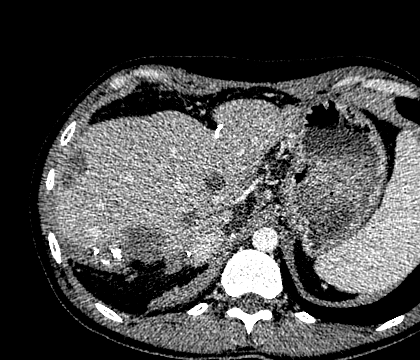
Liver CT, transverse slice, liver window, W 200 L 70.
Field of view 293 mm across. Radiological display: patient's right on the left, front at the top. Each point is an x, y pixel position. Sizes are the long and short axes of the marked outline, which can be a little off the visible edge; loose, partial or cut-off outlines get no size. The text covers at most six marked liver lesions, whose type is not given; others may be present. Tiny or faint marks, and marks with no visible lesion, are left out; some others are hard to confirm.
Description: Four focal liver lesions are marked on this slice. (1) Hypoattenuating lesion in the right lobe, toward the back, at (137, 243). (2) Hypoattenuating lesion, 28 x 16 mm, in the right lobe, at (75, 164). (3) 14 x 14 mm hypoattenuating lesion in the liver, at (215, 182). (4) Hypoattenuating focal lesion, in the right hepatic lobe, at (190, 218). Lesion 1 is hypoattenuating to the liver parenchyma by about 40 HU (50 versus 90 HU).
IMPRESSION: Multiple liver lesions. All are hypoattenuating to the liver.